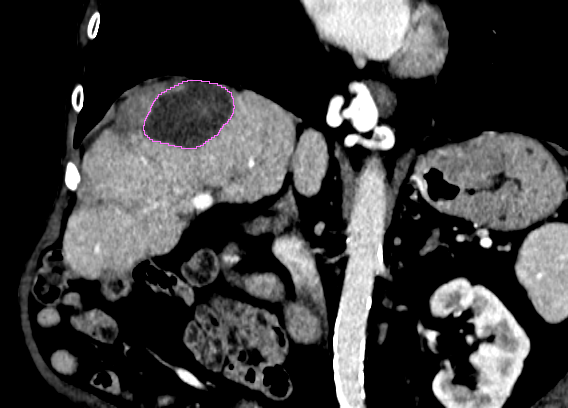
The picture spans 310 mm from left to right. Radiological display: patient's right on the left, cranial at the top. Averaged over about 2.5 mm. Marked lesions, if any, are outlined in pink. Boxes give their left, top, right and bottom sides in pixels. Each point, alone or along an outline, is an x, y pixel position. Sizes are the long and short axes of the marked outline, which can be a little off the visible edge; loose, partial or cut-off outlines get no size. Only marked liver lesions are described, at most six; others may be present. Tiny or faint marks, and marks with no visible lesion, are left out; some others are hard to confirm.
Liver CT with intravenous contrast, portal venous phase, coronal reformatted image, liver window, W 200 L 100.
{"findings": "An oval hypoattenuating lesion is seen in the right hepatic lobe, subcapsular; it measures about 51 x 35 mm on this plane.", "appearance": "It is hypoattenuating to the liver parenchyma by about 85 HU (40 versus 125 HU). It is well circumscribed.", "impression": "Oval hypoattenuating lesion, 5.1 cm, in the right hepatic lobe."}